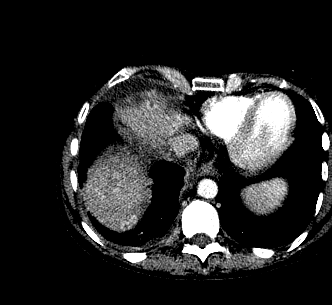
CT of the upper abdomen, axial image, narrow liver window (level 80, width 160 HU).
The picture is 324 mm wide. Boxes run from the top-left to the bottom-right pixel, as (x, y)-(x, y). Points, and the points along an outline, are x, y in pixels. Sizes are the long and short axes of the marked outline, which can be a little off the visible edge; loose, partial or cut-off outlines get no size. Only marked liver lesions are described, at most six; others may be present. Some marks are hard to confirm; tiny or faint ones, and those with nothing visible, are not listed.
On this image: This slice shows two marked liver lesions. (1) Faintly hyperattenuating lesion, 17 by 9 mm, in the right lobe, posteriorly, subcapsular, outline (130, 218) (134, 218) (135, 222) (131, 226) (129, 226) (127, 230) (122, 230) (121, 229) (121, 224) (126, 223) (127, 221) (129, 221). (2) Hypoattenuating focal lesion, 6 mm, in the liver, within (149, 101)-(154, 106). At this size, lesion 2 is too small to characterize. Lesion 1 measures about 85 HU against about 75 HU in the liver around it.
Conclusion: Multiple liver lesions, up to 1.7 cm here.